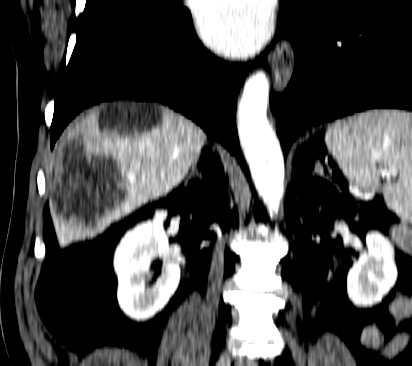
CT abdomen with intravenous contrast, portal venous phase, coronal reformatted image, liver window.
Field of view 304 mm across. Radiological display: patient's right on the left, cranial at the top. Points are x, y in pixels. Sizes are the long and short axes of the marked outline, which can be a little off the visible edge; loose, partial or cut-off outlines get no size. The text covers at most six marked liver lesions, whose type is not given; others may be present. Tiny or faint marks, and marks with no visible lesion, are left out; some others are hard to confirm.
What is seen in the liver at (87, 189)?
Hypoattenuating, poorly enhancing lesion in the right hepatic lobe, about 71 by 57 mm. Its attenuation is about 35 HU; the adjacent liver is about 95 HU.
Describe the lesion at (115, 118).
Hypoattenuating mass lesion in the right lobe, about 50 by 25 mm. Its attenuation is about 25 HU; the adjacent liver is about 95 HU. Its margin is well defined.